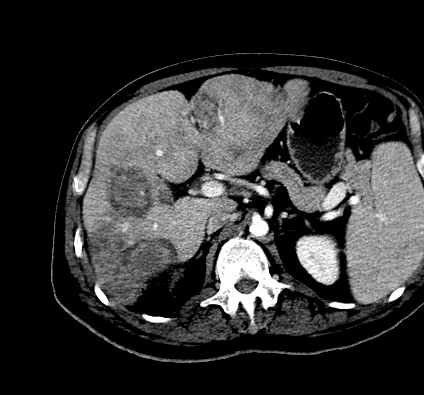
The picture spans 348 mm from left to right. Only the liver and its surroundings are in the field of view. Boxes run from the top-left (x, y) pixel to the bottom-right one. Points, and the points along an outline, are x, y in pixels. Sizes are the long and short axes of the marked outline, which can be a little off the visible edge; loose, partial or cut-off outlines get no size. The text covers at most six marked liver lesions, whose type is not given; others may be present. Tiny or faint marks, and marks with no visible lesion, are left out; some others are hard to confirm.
CT of the upper abdomen, axial slice, narrow liver window (level 90, width 200 HU).
This slice shows at least four marked areas, which belong to at least three liver lesions. (1a) 72 by 45 mm hypoattenuating part in the right hepatic lobe, within (90, 229) to (176, 294). (1b) Hypoattenuating part, 48 by 37 mm, in the right liver lobe, within (107, 166) to (153, 217). (2) Ovoid hypoattenuating lesion, 34 by 24 mm, mainly in the left lobe, within (191, 93) to (219, 133). (3) 13 by 10 mm hypoattenuating lesion in the left lobe, within (229, 146) to (243, 158). Part 1a's attenuation is about 65 HU; the adjacent liver is about 100 HU.